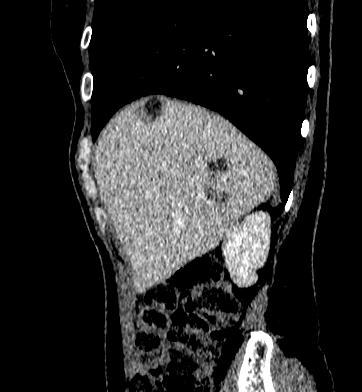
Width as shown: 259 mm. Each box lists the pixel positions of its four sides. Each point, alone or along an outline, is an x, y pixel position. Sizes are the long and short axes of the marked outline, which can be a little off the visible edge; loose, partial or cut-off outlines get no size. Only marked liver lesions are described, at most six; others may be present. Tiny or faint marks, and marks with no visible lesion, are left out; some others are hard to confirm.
CT of the liver with intravenous contrast, portal venous phase, sagittal reformat, liver window, W 160 L 80.
This plane shows three marked areas, which belong to two liver lesions. (1) 21 by 17 mm poorly enhancing, hypoattenuating focal lesion in the right lobe, abutting the liver capsule, within left=138, top=96, right=163, bottom=122. (2a) Ovoid hypoattenuating part, 19 by 12 mm, in the right hepatic lobe, within left=203, top=183, right=227, bottom=205. (2b) Hypoattenuating, poorly enhancing part, 18 by 13 mm, in the right liver lobe, within left=208, top=158, right=227, bottom=180. Lesion 1's attenuation is about 35 HU; the adjacent liver is about 105 HU.